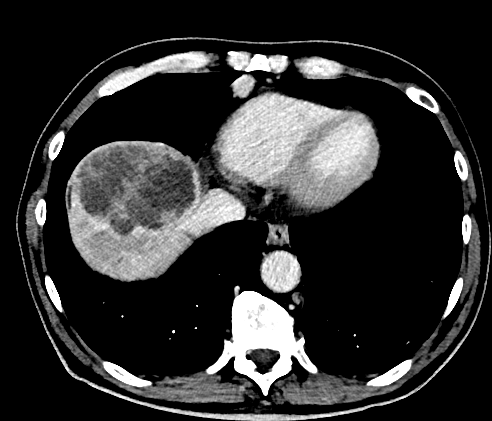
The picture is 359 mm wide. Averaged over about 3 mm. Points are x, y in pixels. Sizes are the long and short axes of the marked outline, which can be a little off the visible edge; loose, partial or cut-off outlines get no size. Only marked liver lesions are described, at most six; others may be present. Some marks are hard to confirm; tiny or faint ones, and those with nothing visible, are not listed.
CT abdomen, portal venous phase, axial slice, liver window, W 150 L 70.
FINDINGS: This slice shows a hypoattenuating, poorly enhancing lesion mostly in the right hepatic lobe, subcapsular, about 8.8 x 6.5 cm. Its attenuation is about 45 HU; the adjacent liver is about 100 HU.
Summary: Hypoattenuating, poorly enhancing lesion mostly in the right hepatic lobe, up to 8.8 cm here.